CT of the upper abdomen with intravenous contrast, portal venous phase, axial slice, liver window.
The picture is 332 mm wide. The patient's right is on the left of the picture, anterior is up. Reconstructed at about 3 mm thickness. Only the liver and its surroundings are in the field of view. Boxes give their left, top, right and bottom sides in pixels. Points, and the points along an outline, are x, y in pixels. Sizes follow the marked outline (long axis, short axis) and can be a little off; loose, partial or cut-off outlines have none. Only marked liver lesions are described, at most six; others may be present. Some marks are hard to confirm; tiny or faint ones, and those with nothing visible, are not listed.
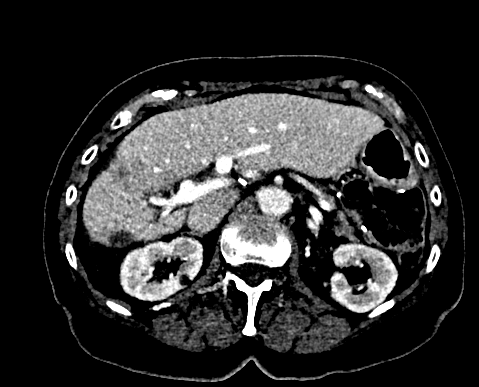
An ovoid hypoattenuating, poorly enhancing lesion is seen in the right hepatic lobe, subcapsular; it measures about 16 x 12 mm on this slice. It is hypoattenuating to the liver parenchyma by about 75 HU (35 versus 110 HU). Outline: (118, 231) (125, 231) (130, 234) (131, 240) (127, 245) (116, 247) (110, 243) (109, 237).